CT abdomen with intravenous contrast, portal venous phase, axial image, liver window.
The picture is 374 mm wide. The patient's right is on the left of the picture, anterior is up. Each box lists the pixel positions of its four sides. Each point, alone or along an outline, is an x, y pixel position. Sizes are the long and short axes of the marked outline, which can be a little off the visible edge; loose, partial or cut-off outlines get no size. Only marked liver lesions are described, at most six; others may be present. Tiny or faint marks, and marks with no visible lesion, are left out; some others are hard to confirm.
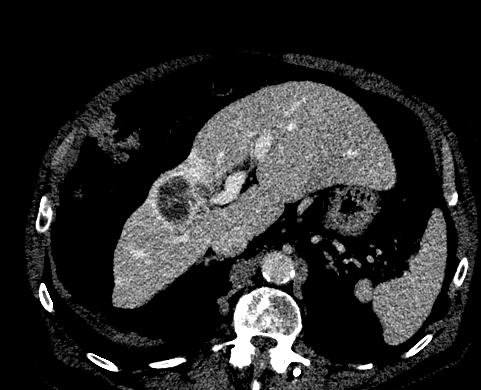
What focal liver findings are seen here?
An ovoid hypoattenuating mass lesion is seen in the liver. It is larger on the slices above.
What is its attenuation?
It is hypoattenuating to the liver parenchyma by about 70 HU (65 versus 135 HU). Its margin is well defined.
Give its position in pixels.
It lies at (174, 199).